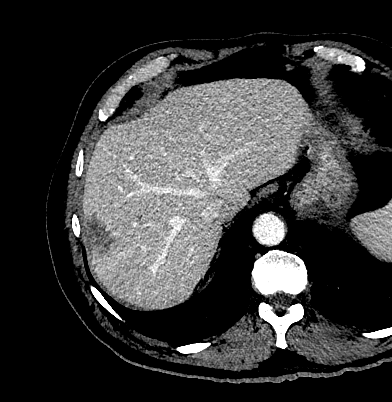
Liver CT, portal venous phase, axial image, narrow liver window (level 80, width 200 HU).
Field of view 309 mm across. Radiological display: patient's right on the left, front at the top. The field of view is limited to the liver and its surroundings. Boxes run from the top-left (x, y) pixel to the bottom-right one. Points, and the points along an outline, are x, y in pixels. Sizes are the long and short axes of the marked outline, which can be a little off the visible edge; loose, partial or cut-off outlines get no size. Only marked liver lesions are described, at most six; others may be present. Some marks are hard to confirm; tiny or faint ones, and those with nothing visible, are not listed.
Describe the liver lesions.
A hypoattenuating, poorly enhancing mass lesion is seen in the right liver lobe. It is larger on the slices below.
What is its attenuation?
It measures about 60 HU against about 105 HU in the liver around it.
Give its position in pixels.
It lies at (98, 238).